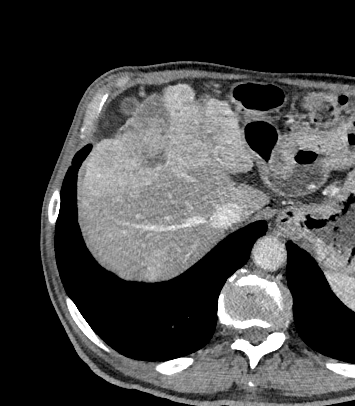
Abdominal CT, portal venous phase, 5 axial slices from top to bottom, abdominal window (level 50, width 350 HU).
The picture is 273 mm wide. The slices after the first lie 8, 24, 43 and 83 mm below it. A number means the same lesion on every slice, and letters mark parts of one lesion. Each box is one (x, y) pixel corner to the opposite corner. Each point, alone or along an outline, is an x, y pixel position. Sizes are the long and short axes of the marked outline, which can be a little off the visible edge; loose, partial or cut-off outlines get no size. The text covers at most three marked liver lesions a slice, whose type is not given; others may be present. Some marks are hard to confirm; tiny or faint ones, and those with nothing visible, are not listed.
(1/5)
This slice shows two marked liver lesions. (1) Hypoattenuating mass lesion, 55 x 30 mm, in the liver, within (128, 96) to (169, 167). (2) Hyperattenuating lesion, in the right hepatic lobe, subcapsular, at (150, 274). Lesion 1 measures about 70 HU against about 100 HU in the liver around it. It enhances only in part, measuring from about 35 to 100 HU.
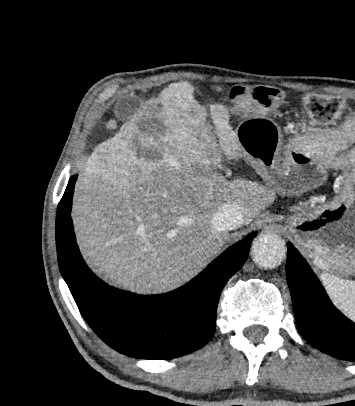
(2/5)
At least two marked liver lesions are seen on this slice. (1) 47 x 26 mm hypoattenuating lesion in the liver, within (131, 101) to (166, 161). (3) Hypoattenuating focal lesion in the left liver lobe, at (193, 113). It is larger on the slices below. Lesion 1 measures about 55 HU against about 95 HU in the liver around it. It enhances only in part, measuring from about 30 to 100 HU.
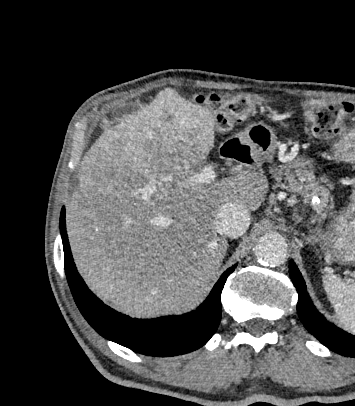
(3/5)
(4) This slice shows a lesion in the liver, about 9 x 7 mm. Its bounding box is (161, 114) to (172, 123).
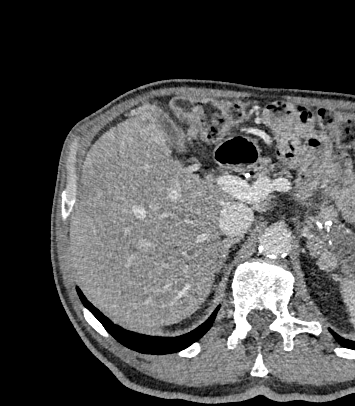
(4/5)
(5) There is a hyperattenuating lesion in the right hepatic lobe. It is hyperattenuating to the liver parenchyma by about 30 HU (100 versus 70 HU). Location on the image: (144, 246).
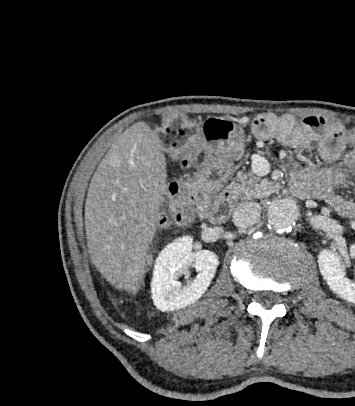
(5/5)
(6) A hyperattenuating focal lesion is seen in the right liver lobe. Position: (115, 163).
Conclusion: Six marked liver lesions are seen on these slices in both lobes. The largest is 3.2 x 5.5 x 4.2 cm in extent (transverse x anteroposterior x craniocaudal), about 31 mL.